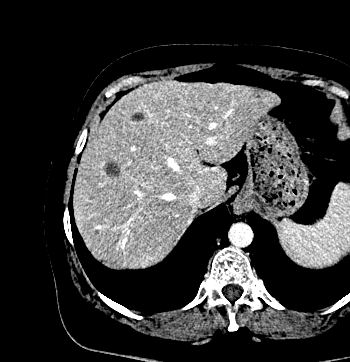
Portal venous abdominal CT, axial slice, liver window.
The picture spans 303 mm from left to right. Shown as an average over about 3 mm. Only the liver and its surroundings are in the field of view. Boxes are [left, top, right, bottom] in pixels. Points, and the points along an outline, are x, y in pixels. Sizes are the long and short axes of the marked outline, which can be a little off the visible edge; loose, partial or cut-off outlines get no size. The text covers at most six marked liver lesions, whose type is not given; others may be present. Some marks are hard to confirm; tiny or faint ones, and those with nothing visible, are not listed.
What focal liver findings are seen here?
This slice shows at least two marked liver lesions. (1) Round poorly enhancing, hypoattenuating focal lesion, 1.5 x 1.3 cm, in the right hepatic lobe, within [105, 160, 120, 175]. (2) 1.0 x 0.7 cm hypoattenuating focal lesion in the liver, within [132, 113, 143, 120].
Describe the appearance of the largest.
Lesion 1 is hypoattenuating to the liver parenchyma by about 50 HU (35 versus 85 HU).